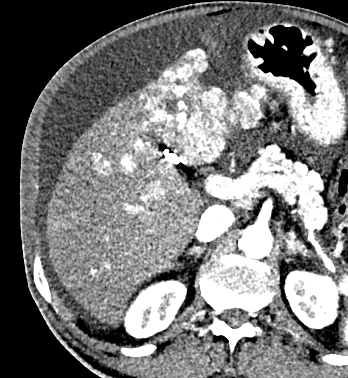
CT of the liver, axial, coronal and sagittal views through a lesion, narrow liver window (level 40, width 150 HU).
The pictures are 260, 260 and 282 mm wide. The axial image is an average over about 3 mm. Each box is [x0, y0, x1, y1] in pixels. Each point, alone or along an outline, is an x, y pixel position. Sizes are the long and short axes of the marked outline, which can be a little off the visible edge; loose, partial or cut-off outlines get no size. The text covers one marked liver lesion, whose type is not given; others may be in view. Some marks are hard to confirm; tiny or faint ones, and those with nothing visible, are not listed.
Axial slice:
There is an ovoid hyperattenuating focal lesion in the right lobe, measuring about 1.9 x 1.4 cm. It measures about 90 HU against about 60 HU in the liver around it. It lies within [143, 185, 166, 203].
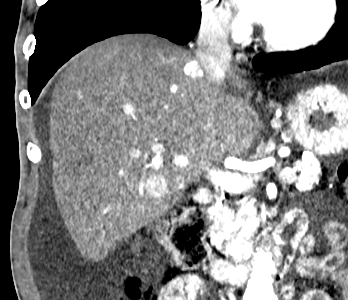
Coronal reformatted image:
2.0 x 1.7 cm. Its bounding box is [144, 176, 165, 195].
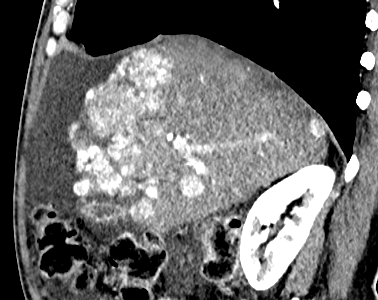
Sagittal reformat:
2.0 x 1.7 cm. It lies within [182, 176, 204, 195].
Summary: The lesion has a longest axial diameter of 21 mm over all slices, spans 15 mm from top to bottom and holds about 2.9 mL.